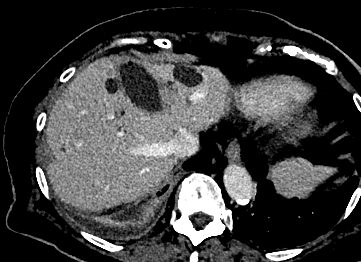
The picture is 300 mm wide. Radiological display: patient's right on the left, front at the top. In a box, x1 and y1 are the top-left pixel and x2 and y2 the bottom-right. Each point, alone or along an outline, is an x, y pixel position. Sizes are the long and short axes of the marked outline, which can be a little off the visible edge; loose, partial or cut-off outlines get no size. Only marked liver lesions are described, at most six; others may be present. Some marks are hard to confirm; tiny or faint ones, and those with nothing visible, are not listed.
CT of the upper abdomen, portal venous phase, transverse slice, liver window.
FINDINGS: There are at least three marked areas on this slice; they are parts of at least two liver lesions. (1a) 50 x 27 mm oval hypoattenuating part in the liver, outline 126,62 137,63 148,72 158,85 161,94 162,106 157,113 154,114 145,113 135,107 129,100 121,80 121,67. (2) 25 x 18 mm hypoattenuating lesion in the left liver lobe, outline 183,63 187,63 196,69 201,76 201,80 199,83 192,86 187,86 175,79 174,69 176,66. (1b) Rounded hypoattenuating part, 13 x 12 mm, in the liver, outline 108,79 116,79 119,82 119,87 115,92 109,92 107,90 106,81. Part 1a's attenuation is about 15 HU; the adjacent liver is about 85 HU. Its margin is well defined.
Impression: Multiple liver lesions, up to 5.0 cm here. All are hypoattenuating to the liver.